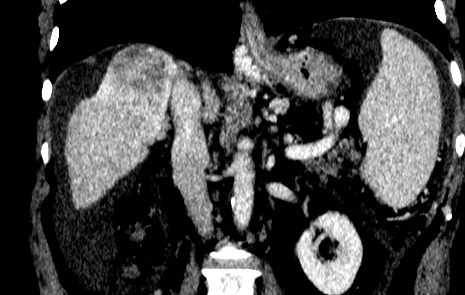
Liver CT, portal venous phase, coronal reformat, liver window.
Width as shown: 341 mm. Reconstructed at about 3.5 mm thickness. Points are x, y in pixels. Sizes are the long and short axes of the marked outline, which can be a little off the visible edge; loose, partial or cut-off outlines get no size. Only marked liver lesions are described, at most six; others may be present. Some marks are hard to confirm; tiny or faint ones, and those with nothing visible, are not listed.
- Findings: Hypoattenuating lesion mostly in the right hepatic lobe, about 44 by 36 mm.
- Appearance: It is hypoattenuating to the liver parenchyma by about 30 HU (85 versus 115 HU).
- Impression: Hypoattenuating lesion mostly in the right hepatic lobe, up to 4.4 cm here.